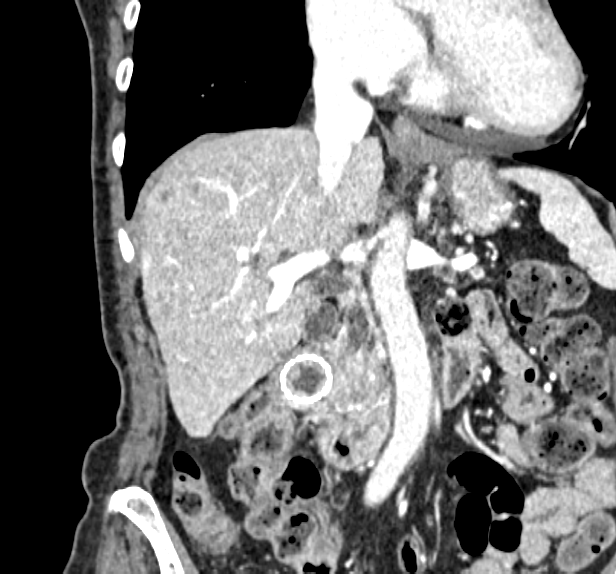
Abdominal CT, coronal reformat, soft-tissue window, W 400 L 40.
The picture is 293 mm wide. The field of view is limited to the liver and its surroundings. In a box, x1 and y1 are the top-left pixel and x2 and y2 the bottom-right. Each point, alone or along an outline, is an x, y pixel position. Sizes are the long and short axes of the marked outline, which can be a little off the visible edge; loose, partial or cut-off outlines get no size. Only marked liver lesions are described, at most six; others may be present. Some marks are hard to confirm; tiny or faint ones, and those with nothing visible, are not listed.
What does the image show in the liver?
A hypoattenuating focal lesion is seen in the right lobe.
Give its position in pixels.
Position: (166, 195).